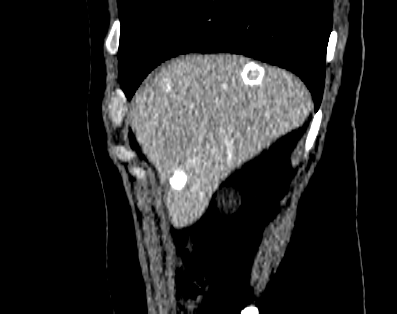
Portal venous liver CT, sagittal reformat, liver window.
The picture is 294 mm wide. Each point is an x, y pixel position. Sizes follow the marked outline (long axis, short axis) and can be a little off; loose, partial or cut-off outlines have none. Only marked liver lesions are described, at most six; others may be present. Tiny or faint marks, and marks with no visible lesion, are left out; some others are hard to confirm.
Two marked liver lesions are seen on this plane. (1) Rounded hyperattenuating lesion, 1.7 x 1.5 cm, in the right liver lobe, posteriorly, subcapsular, at (253, 74). (2) Markedly hyperattenuating lesion in the right hepatic lobe, at (179, 179). Lesion 1's attenuation is about 155 HU; the adjacent liver is about 95 HU. It contains markedly hyperattenuating material (over 300 HU).